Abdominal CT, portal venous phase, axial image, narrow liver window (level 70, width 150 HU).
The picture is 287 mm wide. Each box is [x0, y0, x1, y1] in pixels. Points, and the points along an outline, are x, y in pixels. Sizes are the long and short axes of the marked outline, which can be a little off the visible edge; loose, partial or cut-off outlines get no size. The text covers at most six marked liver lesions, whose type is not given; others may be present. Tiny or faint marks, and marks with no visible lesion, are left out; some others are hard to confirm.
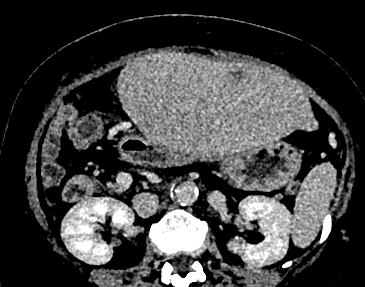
- Findings: This slice shows a round hypoattenuating lesion in the liver, about 10 x 9 mm.
- Appearance: Its attenuation is about 50 HU; the adjacent liver is about 75 HU.
- Position: Its outline runs through 237,69 242,69 244,72 244,76 241,79 237,79 233,76 233,72.
- Impression: Round hypoattenuating lesion, 1.0 cm, in the liver.